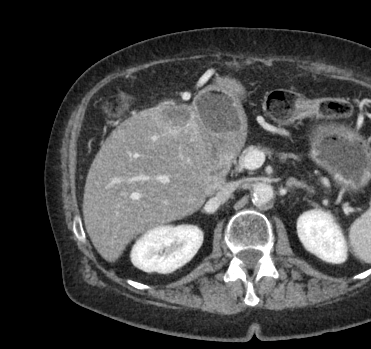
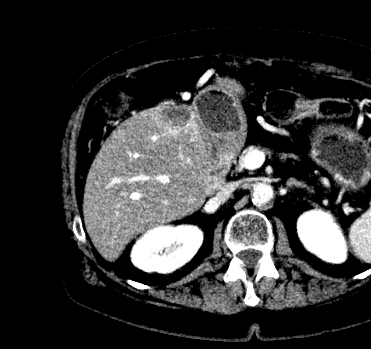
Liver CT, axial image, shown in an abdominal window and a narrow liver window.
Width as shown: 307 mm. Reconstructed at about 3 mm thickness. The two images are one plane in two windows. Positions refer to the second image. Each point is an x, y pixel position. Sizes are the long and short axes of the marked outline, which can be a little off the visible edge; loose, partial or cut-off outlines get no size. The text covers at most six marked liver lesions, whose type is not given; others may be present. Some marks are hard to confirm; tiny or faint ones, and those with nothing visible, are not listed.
FINDINGS: There is a hypoattenuating focal lesion in the liver, measuring about 2.3 x 1.7 cm. It is hypoattenuating to the liver parenchyma by about 45 HU (45 versus 90 HU).
Conclusion: Hypoattenuating focal lesion in the liver, up to 2.3 cm here.